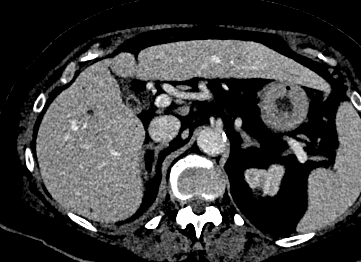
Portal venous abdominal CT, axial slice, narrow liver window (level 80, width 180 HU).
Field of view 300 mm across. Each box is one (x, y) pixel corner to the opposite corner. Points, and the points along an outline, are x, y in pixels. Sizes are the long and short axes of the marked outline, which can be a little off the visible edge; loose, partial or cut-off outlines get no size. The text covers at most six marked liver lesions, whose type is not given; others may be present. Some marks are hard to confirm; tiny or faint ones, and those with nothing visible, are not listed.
On this image: There is a hypoattenuating focal lesion in the right lobe, measuring about 0.5 cm. Position: (87, 109) to (93, 114).
Conclusion: Hypoattenuating focal lesion in the right lobe, up to 5 mm here.